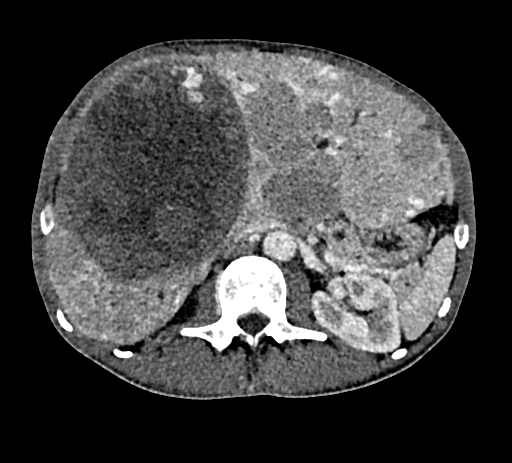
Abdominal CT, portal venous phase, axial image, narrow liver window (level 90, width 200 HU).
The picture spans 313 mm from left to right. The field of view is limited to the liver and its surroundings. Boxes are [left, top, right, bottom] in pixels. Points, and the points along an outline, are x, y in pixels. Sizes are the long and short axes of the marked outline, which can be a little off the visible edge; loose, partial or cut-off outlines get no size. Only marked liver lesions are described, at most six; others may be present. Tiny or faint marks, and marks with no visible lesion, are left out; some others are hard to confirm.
Description: This slice shows three marked areas, which belong to two liver lesions. (1a) Large lobulated hypoattenuating part, in the liver, at (153, 181). (2) 2.6 x 2.4 cm rounded hypoattenuating lesion in the left liver lobe, outline 419,129 427,129 431,131 437,142 437,154 425,167 410,166 403,161 398,150 401,137. (1b) 1.3 x 1.2 cm round hypoattenuating part in the right liver lobe, toward the back, outline 126,314 130,315 134,322 134,330 127,335 122,334 115,327 117,319. Part 1a is hypoattenuating to the liver parenchyma by about 50 HU (50 versus 100 HU). It is partially enhancing, ranging from about 25 to 95 HU. It may consist of adjoining lesions.
Summary: Multiple liver lesions in both lobes. All are hypoattenuating to the liver.